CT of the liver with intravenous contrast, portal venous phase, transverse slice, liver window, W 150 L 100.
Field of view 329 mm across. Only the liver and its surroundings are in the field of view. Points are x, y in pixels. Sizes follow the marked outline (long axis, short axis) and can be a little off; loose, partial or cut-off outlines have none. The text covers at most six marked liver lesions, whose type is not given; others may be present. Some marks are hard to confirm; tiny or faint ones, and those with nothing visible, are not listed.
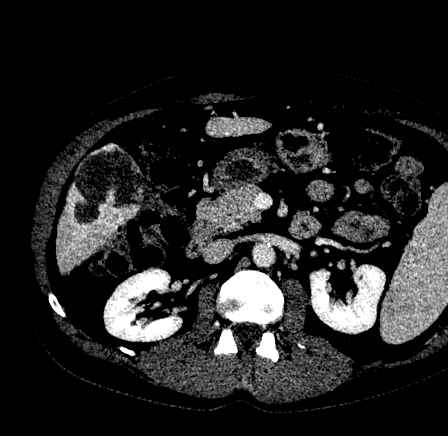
{"findings": "Large hypoattenuating, poorly enhancing mass in the right liver lobe. This slice passes near its lower end.", "appearance": "Its attenuation is about 40 HU; the adjacent liver is about 120 HU.", "position": "It lies at (108, 176).", "impression": "Large hypoattenuating, poorly enhancing mass in the right liver lobe."}